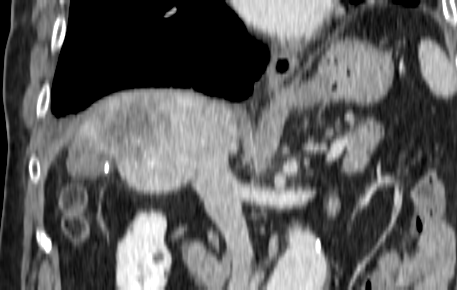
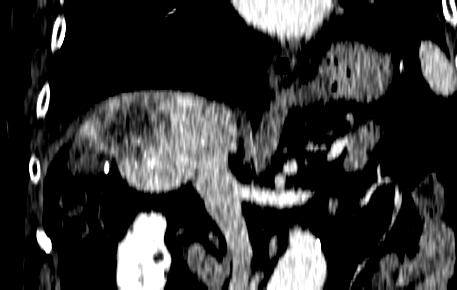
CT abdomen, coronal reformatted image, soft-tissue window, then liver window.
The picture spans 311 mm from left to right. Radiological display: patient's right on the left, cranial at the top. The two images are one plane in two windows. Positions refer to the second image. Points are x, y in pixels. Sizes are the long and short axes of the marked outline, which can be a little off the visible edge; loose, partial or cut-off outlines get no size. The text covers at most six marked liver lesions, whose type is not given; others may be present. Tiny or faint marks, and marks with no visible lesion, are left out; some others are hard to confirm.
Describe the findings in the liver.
A hypoattenuating lesion is seen in the right liver lobe; it measures about 50 x 47 mm on this plane.
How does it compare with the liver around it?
It is hypoattenuating to the liver parenchyma by about 50 HU (70 versus 120 HU). Its attenuation is heterogeneous, from about 35 to 110 HU.